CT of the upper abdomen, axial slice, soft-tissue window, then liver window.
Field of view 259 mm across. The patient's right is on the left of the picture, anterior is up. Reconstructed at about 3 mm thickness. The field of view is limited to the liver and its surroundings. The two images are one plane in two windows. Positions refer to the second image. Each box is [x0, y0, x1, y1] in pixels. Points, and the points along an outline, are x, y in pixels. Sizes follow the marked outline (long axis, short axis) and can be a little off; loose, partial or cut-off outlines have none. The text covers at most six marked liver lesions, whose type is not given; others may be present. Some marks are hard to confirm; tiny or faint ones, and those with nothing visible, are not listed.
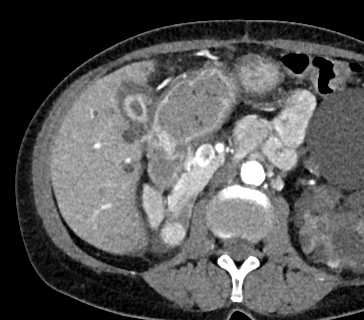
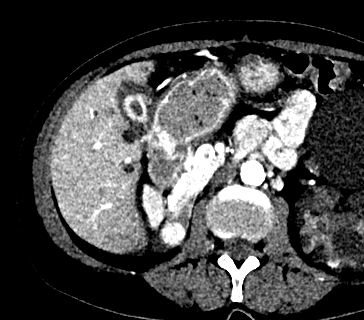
This slice shows three marked liver lesions. (1) Round hypoattenuating focal lesion, 1.3 x 1.1 cm, in the right lobe, outline 129,126 136,128 138,131 138,137 131,143 124,141 122,137 123,131. (2) 0.7 cm hypoattenuating lesion in the right liver lobe, outline 129,164 133,166 133,170 131,172 127,172 124,169 125,166. (3) Hypoattenuating lesion in the right lobe, at (95, 114). At this size, lesion 2 is too small to characterize. Lesion 1's attenuation is about 15 HU; the adjacent liver is about 100 HU.